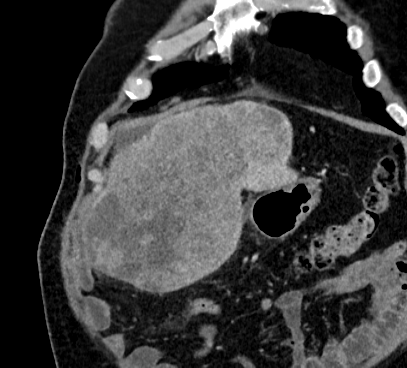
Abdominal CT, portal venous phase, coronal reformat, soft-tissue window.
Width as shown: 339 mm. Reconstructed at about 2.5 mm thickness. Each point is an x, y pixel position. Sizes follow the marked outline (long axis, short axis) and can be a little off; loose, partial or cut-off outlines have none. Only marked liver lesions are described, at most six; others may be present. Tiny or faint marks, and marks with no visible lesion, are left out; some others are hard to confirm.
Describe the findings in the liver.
There is a large lobulated mass in the liver, abutting the liver capsule.
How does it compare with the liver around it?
It enhances only in part, measuring from about 25 to 90 HU. Its outline is notched, as when neighboring lesions touch.
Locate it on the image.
Location on the image: (172, 215).